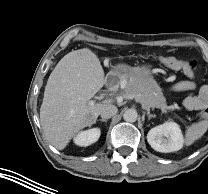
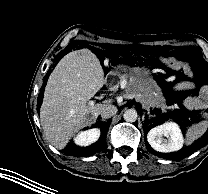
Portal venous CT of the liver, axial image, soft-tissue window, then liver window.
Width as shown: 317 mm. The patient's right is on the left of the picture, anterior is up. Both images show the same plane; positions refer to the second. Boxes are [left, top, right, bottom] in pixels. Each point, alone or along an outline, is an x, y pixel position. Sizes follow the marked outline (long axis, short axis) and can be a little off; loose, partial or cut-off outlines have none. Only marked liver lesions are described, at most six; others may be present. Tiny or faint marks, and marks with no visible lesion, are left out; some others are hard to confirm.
- Findings: Hypoattenuating lesion in the right lobe, about 20 x 18 mm.
- Appearance: It measures about 70 HU against about 90 HU in the liver around it.
- Position: [83, 113, 94, 124].
- Impression: Hypoattenuating lesion in the right lobe, up to 2.0 cm here.